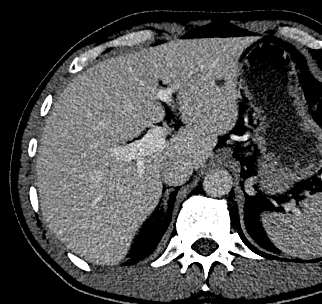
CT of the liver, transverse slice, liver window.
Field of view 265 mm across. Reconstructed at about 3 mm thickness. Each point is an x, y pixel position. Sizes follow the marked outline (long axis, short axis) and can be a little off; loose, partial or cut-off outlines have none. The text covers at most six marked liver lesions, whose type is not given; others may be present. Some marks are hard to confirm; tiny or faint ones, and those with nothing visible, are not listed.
FINDINGS: There is a hypoattenuating lesion in the left hepatic lobe, measuring about 8 by 6 mm. It lies at (220, 82).
IMPRESSION: Hypoattenuating lesion in the left hepatic lobe, 8 mm on this slice.